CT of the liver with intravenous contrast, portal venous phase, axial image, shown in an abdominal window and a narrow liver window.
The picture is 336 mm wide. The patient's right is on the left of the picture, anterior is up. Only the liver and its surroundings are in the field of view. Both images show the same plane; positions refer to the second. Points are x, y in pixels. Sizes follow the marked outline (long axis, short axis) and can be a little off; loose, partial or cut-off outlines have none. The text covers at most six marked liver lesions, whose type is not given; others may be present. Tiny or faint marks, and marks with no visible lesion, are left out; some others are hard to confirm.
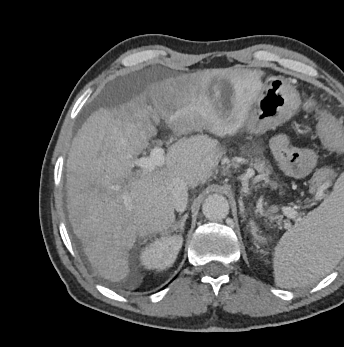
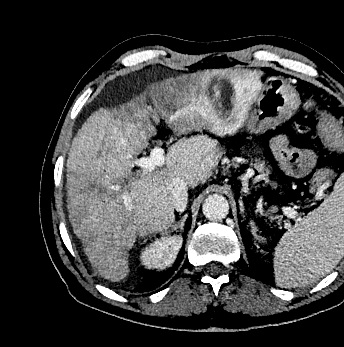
This slice shows two marked liver lesions. (1) Oval hypoattenuating lesion, 40 by 27 mm, in the left hepatic lobe, at (220, 91). (2) Mildly hypoattenuating lesion mainly in the left lobe, at (170, 103). Lesion 1's attenuation is about 30 HU; the adjacent liver is about 85 HU.